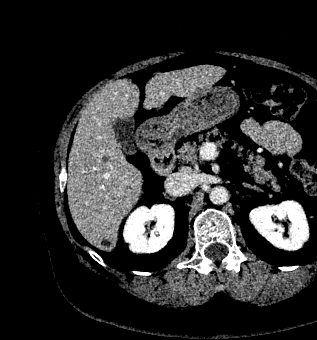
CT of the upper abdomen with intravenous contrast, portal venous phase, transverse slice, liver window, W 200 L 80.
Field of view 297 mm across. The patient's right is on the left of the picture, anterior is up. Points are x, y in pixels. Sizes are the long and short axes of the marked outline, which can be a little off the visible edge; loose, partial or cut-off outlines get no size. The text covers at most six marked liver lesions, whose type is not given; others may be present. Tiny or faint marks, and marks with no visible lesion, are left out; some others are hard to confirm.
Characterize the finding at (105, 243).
Hypoattenuating lesion in the right liver lobe, toward the back, about 1.1 x 0.8 cm. Its attenuation is about 10 HU; the adjacent liver is about 90 HU.
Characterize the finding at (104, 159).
Hypoattenuating lesion in the right liver lobe, about 0.6 cm. At this size it is too small to characterize.